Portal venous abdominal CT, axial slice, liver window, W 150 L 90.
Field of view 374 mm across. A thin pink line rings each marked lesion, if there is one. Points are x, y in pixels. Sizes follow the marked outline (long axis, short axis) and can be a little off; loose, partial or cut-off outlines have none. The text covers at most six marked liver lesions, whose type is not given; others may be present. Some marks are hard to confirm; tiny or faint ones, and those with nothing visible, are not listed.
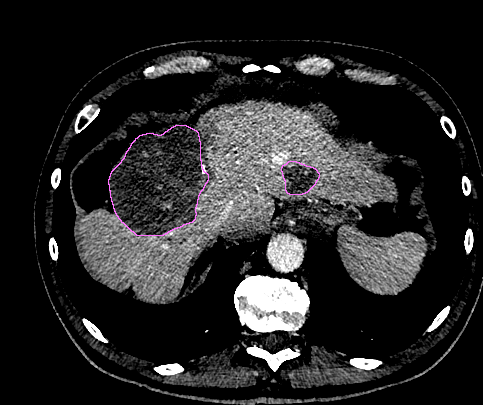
- Findings: This slice shows two marked liver lesions. (1) 9.2 x 7.3 cm poorly enhancing, hypoattenuating lesion mainly in the right lobe, subcapsular, at (155, 189). (2) 2.9 x 2.4 cm round hypoattenuating, poorly enhancing lesion in the left hepatic lobe, at (299, 179).
- Appearance: Lesion 1 measures about 40 HU against about 90 HU in the liver around it.
- Impression: Two liver lesions in both lobes, the largest 9.2 cm on this slice.